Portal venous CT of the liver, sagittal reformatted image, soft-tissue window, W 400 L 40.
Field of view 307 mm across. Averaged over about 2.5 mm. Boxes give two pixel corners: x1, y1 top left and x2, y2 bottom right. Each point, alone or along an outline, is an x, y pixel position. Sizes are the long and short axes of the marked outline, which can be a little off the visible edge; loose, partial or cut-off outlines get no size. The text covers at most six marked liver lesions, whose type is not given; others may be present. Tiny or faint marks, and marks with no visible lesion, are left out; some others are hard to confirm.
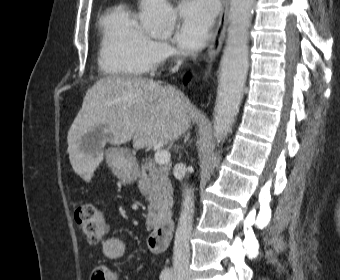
On this image: A hypoattenuating mass is seen in the left hepatic lobe; it measures about 33 x 26 mm on this plane. Its attenuation is about 25 HU; the adjacent liver is about 80 HU. Its bounding box is x1=77 y1=125 x2=112 y2=157.
IMPRESSION: Hypoattenuating mass in the left hepatic lobe, up to 3.3 cm here.